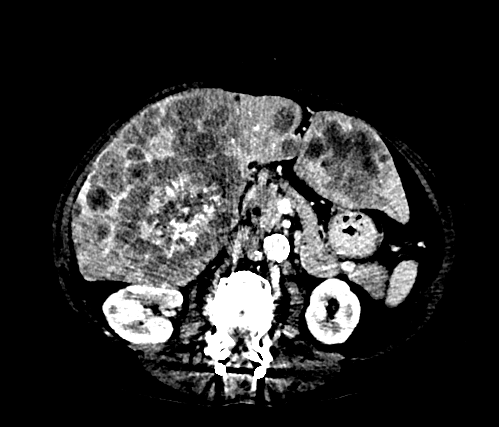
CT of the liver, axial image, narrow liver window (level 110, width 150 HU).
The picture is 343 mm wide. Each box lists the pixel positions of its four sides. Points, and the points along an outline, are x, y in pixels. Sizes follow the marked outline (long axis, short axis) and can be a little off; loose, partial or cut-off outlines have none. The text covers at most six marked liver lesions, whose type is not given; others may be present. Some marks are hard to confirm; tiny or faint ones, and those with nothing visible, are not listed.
FINDINGS: One marked liver lesion appears as at least four separate parts on this slice. (1a) Large hypoattenuating part, in the liver, at (180, 184). (1b) Hypoattenuating part in the left lobe, 8.1 x 4.9 cm overall, outline (331, 121) (344, 131) (370, 133) (387, 154) (380, 165) (383, 182) (377, 194) (381, 204) (374, 199) (355, 203) (341, 193) (327, 191) (327, 173) (319, 160) (306, 158) (301, 150) (288, 156) (281, 151) (285, 139) (303, 146) (320, 136). (1c) 2.2 x 1.6 cm hypoattenuating part in the left liver lobe, outline (288, 104) (293, 105) (296, 109) (296, 122) (288, 132) (280, 134) (276, 132) (272, 126) (274, 114) (279, 108). (1d) Hypoattenuating part, 1.3 x 1.1 cm, in the right lobe, outline (95, 222) (102, 222) (108, 226) (109, 233) (105, 237) (100, 238) (95, 232) (93, 228) (93, 224). Part 1a measures about 100 HU against about 125 HU in the liver around it. It is heterogeneous, ranging from about 65 to 155 HU.